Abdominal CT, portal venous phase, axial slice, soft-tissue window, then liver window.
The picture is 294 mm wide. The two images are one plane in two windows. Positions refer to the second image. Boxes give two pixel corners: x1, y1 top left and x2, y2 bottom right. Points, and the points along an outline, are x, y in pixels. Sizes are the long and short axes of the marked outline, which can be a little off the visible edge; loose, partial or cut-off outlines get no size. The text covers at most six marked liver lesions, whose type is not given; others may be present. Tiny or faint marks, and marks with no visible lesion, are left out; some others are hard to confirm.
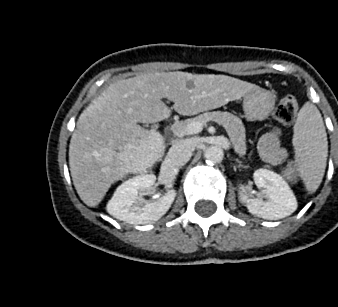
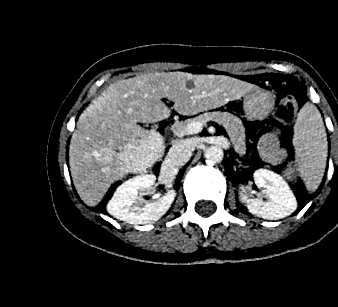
Description: At least two marked liver lesions are seen on this slice. (1) Hyperattenuating mass lesion, mostly in the right hepatic lobe, at (146, 152). (2) Hypoattenuating lesion in the left liver lobe, at (190, 83). It is larger on the slices below. Lesion 1's attenuation is about 130 HU; the adjacent liver is about 105 HU.
Impression: Multiple liver lesions in both lobes.